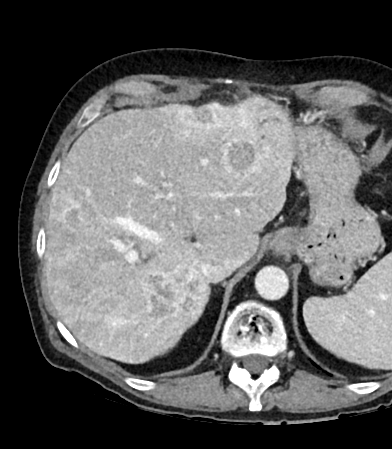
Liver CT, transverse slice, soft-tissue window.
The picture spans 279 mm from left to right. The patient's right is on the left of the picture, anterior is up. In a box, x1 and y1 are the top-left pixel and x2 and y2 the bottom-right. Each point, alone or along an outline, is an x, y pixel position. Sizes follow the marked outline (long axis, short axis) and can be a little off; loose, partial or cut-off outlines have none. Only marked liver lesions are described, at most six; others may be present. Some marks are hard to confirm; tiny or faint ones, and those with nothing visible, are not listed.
This slice shows at least three marked liver lesions. (1) Lobulated mass lesion in the right liver lobe, at (163, 295). (2) 2.2 x 2.0 cm rounded hypoattenuating lesion in the left hepatic lobe, outline 237,143 247,143 254,150 253,163 247,170 242,173 234,171 228,162 229,148 232,144. (3) Lesion, in the left lobe, subcapsular, at (202, 114). It is larger on the slices below. Lesion 1 is heterogeneous, ranging from about 85 to 175 HU. It may consist of adjoining lesions.